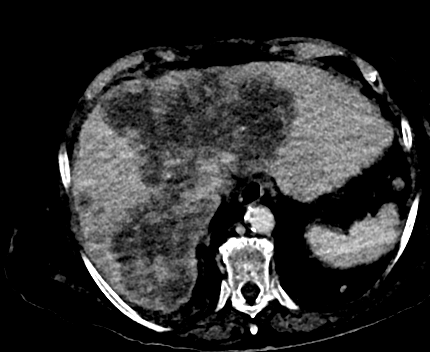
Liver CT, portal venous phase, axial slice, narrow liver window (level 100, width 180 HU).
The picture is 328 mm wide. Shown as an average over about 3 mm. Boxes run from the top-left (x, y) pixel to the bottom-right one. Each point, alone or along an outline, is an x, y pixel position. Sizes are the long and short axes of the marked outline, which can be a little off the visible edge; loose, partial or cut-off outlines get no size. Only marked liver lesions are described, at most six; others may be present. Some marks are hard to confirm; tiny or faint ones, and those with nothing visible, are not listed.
Description: One marked liver lesion appears as at least two separate parts on this slice. (1a) Hypoattenuating part, 198 x 109 mm overall, in the liver, within (99, 69) to (297, 309). (1b) 15 x 12 mm hypoattenuating part in the right liver lobe, outline 83,193 87,194 92,199 92,208 90,210 83,210 77,205 77,197. Part 1a is hypoattenuating to the liver parenchyma by about 50 HU (55 versus 105 HU). It is partially enhancing, ranging from about 30 to 90 HU. It could be a cluster of lesions or two adjacent lesions that have merged.